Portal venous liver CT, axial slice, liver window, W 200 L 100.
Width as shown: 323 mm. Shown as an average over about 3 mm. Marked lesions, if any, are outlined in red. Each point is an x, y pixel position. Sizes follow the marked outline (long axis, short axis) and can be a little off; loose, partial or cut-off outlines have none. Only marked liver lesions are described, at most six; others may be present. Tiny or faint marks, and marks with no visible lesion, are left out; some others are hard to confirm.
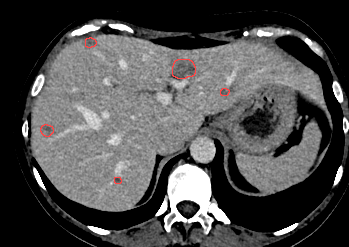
On this image: Five focal liver lesions are marked on this slice. (1) Hypoattenuating focal lesion, 21 by 17 mm, in the left lobe, at (182, 68). (2) Hypoattenuating lesion, 11 by 9 mm, in the right lobe, at (46, 130). (3) Hypoattenuating lesion, 9 mm, in the liver, at (90, 42). (4) 7 mm hypoattenuating lesion in the left liver lobe, at (224, 92). (5) 6 mm hypoattenuating lesion in the right liver lobe, toward the back, at (117, 180). At this size, lesions 3, 4 and 5 are too small to characterize. Lesion 1 measures about 80 HU against about 110 HU in the liver around it.
IMPRESSION: Multiple liver lesions in both lobes, up to 2.1 cm here. All are hypoattenuating to the liver.